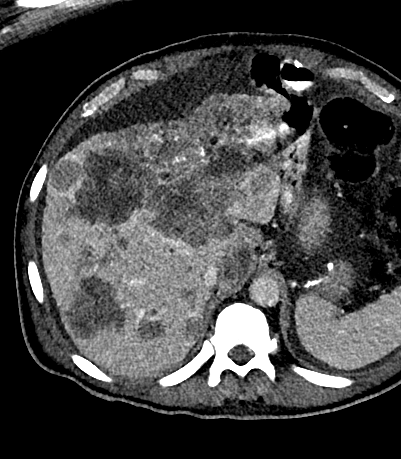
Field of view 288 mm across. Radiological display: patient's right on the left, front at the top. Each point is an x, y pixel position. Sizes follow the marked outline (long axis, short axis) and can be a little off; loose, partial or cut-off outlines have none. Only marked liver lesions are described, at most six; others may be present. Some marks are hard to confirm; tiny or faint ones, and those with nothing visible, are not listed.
Portal venous liver CT, axial image, liver window.
Findings: There are at least nine marked areas on this slice; they are parts of at least seven liver lesions. (1a) Large hypoattenuating part in the liver, at (112, 183). (2a) 47 x 42 mm poorly enhancing, hypoattenuating part in the right liver lobe, posteriorly, at (94, 309). (1b) 31 x 24 mm poorly enhancing, hypoattenuating part in the liver, at (235, 264). (3) 19 x 15 mm poorly enhancing, hypoattenuating lesion in the right liver lobe, posteriorly, at (148, 330). (4) 15 x 13 mm rounded hypoattenuating lesion in the liver, at (194, 329). (2b) Hypoattenuating part in the right hepatic lobe, at (85, 262). Part 1a's attenuation is about 60 HU; the adjacent liver is about 95 HU. It enhances only in part, measuring from about 30 to 90 HU. It may consist of adjoining lesions.
Summary: Multiple liver lesions in both lobes. All are hypoattenuating to the liver.